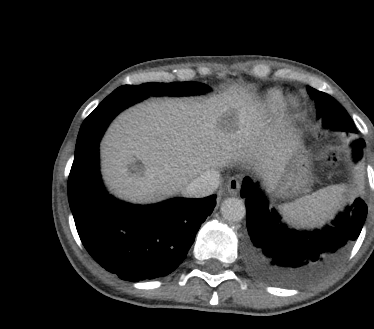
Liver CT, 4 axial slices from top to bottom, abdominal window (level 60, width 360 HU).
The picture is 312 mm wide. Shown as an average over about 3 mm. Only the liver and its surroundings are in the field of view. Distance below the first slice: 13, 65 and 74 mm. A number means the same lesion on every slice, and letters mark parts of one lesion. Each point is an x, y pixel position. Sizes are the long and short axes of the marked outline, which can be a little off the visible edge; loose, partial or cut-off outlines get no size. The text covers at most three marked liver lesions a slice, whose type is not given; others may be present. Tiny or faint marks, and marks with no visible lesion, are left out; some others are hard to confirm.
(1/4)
Two marked liver lesions are seen on this slice. (1) 2.2 x 1.8 cm hypoattenuating lesion in the left lobe, at (228, 122). (2) 1.6 x 1.5 cm hypoattenuating focal lesion in the right hepatic lobe, at (136, 167). Lesion 1 measures about 55 HU against about 95 HU in the liver around it.
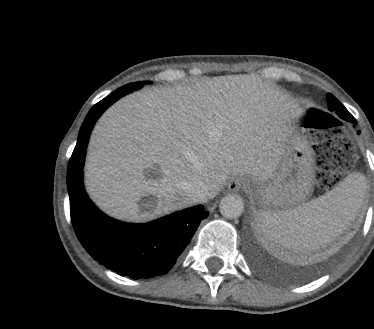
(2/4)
This slice shows three marked liver lesions. (3) 1.8 x 1.6 cm hypoattenuating lesion in the right lobe, at (147, 204). (4) Hypoattenuating lesion, 1.8 x 1.5 cm, in the liver, at (154, 172). (5) Hypoattenuating lesion in the liver, at (178, 200). This slice passes near its upper end. Lesion 3 measures about 30 HU against about 85 HU in the liver around it.
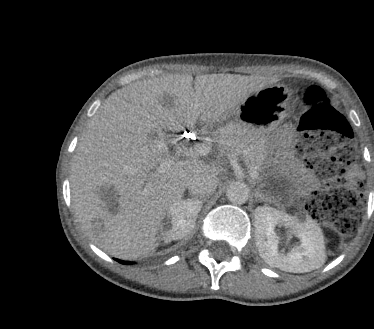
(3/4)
Four marked liver lesions are seen on this slice. (6) Oval hypoattenuating focal lesion, 2.6 x 1.8 cm, in the right liver lobe, at (109, 197). (7) 1.4 x 1.3 cm hypoattenuating lesion in the liver, at (167, 100). (8) Hypoattenuating lesion, in the right lobe, posteriorly, at (98, 226). It is larger on the slices below. Lesion 6 measures about 40 HU against about 90 HU in the liver around it.
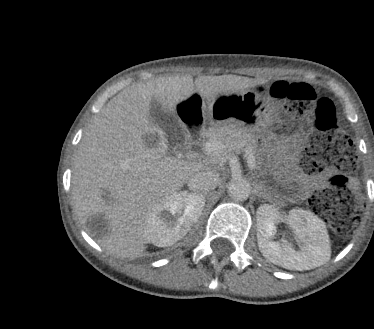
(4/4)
Three focal liver lesions are marked on this slice. (8) 2.5 x 2.2 cm rounded hypoattenuating lesion in the right lobe, toward the back, at (97, 226). (9) 1.6 x 1.5 cm rounded hypoattenuating lesion in the liver, at (152, 140). (6) Hypoattenuating lesion, in the right liver lobe, at (107, 196). This slice passes near its lower end. Lesion 8 is hypoattenuating to the liver parenchyma by about 55 HU (35 versus 90 HU).
Conclusion: These slices show nine marked liver lesions in both lobes. The largest by volume has a longest axial diameter of 25 mm over all slices, spans 26 mm from top to bottom and holds about 6.6 mL.